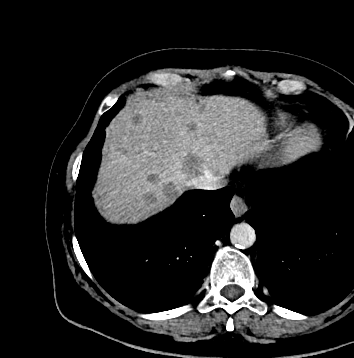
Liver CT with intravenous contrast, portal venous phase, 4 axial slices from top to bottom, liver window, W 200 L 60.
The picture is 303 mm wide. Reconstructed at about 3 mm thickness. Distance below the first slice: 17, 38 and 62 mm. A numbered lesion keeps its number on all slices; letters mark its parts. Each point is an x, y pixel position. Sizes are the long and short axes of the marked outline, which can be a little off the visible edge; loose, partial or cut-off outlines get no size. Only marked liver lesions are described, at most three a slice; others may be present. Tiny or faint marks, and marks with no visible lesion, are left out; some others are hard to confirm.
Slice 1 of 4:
Six focal liver lesions are marked on this slice. (1) 1.9 x 1.9 cm hypoattenuating lesion in the liver, at (192, 165). (2) Hypoattenuating lesion, 1.3 x 1.2 cm, in the liver, at (169, 189). (3) 1.0 x 0.8 cm hypoattenuating focal lesion in the right liver lobe, at (150, 197). Lesion 1 measures about 60 HU against about 95 HU in the liver around it.
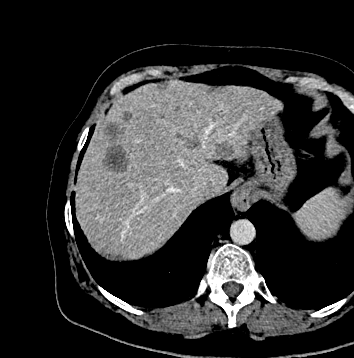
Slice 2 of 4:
There are at least five marked areas on this slice; they are parts of at least four liver lesions. (4) 2.4 x 2.2 cm round hypoattenuating, poorly enhancing lesion in the right liver lobe, at (115, 159). (5a) 1.6 x 1.4 cm round poorly enhancing, hypoattenuating part in the right hepatic lobe, toward the front, at (113, 131). (6) Poorly enhancing, hypoattenuating lesion, 1.6 x 1.3 cm, in the left lobe, at (224, 150). Lesion 4 measures about 40 HU against about 75 HU in the liver around it.
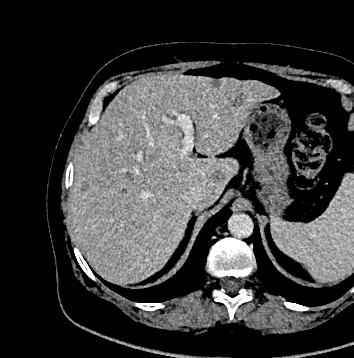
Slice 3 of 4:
At least four marked liver lesions are seen on this slice. (7) 1.4 x 1.2 cm round hypoattenuating focal lesion in the left liver lobe, at (237, 99). (8) 1.2 x 1.0 cm hypoattenuating lesion in the liver, at (217, 176). (9) 0.8 cm hypoattenuating lesion in the left lobe, abutting the liver capsule, at (215, 83). At this size, lesion 9 is too small to characterize. Lesion 7 is hypoattenuating to the liver parenchyma by about 20 HU (55 versus 75 HU).
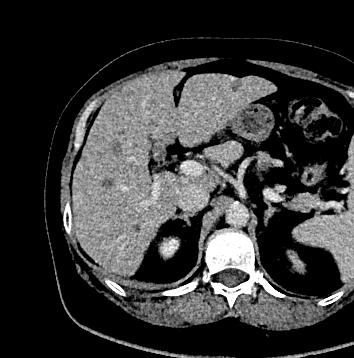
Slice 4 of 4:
This slice shows four marked liver lesions. (10) Hypoattenuating lesion, 1.0 x 1.0 cm, in the right lobe, at (116, 148). (11) 1.1 x 0.9 cm rounded hypoattenuating lesion in the right lobe, at (107, 182). (12) Hypoattenuating lesion, 0.9 x 0.7 cm, in the left hepatic lobe, at (235, 86). Lesion 12 is too small to characterize. Lesion 10's attenuation is about 50 HU; the adjacent liver is about 75 HU.
Conclusion: The scan holds more than 15 marked liver lesions in both lobes. The largest by volume has a longest axial diameter of 24 mm over all slices, spans 22 mm from top to bottom and holds about 5.8 mL.